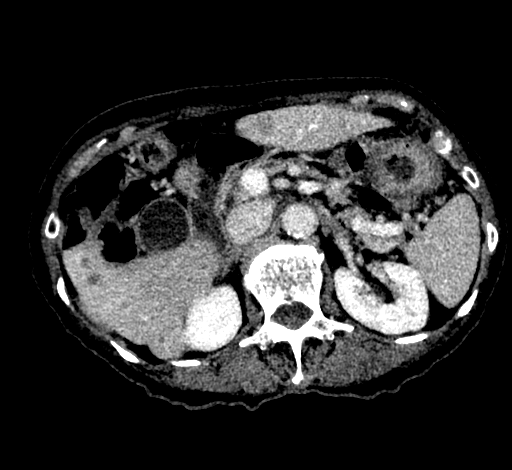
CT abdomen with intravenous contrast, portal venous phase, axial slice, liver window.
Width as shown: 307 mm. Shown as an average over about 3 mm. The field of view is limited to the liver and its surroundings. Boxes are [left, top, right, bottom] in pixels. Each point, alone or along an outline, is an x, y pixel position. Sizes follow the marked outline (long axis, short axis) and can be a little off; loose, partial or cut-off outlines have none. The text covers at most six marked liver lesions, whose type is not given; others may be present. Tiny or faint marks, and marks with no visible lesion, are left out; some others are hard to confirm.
On this image: Two marked liver lesions are seen on this slice. (1) Round hypoattenuating focal lesion, 10 by 8 mm, in the left liver lobe, outline 264,118 268,118 271,125 269,130 265,133 261,132 258,125 259,121. (2) Hypoattenuating lesion in the right liver lobe, at (93, 278). It is larger on the slices above. Lesion 1's attenuation is about 95 HU; the adjacent liver is about 115 HU.
Impression: Multiple liver lesions in both lobes, up to 1.0 cm here.